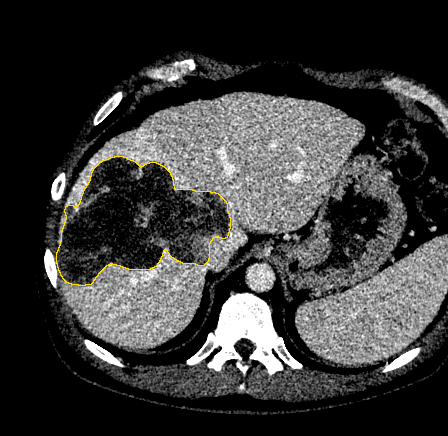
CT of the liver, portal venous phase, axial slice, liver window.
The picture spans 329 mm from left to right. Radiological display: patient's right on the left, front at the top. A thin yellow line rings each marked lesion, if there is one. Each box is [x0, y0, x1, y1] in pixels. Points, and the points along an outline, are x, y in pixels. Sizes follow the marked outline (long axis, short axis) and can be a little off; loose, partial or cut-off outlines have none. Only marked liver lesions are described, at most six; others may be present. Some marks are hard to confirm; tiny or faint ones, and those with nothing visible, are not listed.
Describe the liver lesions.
A lobulated hypoattenuating mass lesion is seen mostly in the right hepatic lobe; it measures about 132 x 86 mm overall on this slice.
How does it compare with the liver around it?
It is hypoattenuating to the liver parenchyma by about 80 HU (40 versus 120 HU). It enhances only in part. Its outline is notched, as when neighboring lesions touch. Its margin is well defined.